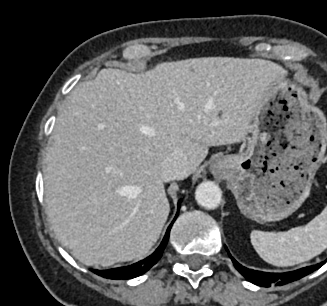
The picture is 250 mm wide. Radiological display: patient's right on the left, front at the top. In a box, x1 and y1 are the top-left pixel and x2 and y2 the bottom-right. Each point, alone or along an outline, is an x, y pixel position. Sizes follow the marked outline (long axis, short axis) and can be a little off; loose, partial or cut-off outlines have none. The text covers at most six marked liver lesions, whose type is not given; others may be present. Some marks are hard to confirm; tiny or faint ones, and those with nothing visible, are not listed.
CT of the upper abdomen with intravenous contrast, portal venous phase, axial image, soft-tissue window.
Description: Two focal liver lesions are marked on this slice. (1) Hypoattenuating focal lesion, 6 mm, in the left lobe, within x1=217 y1=111 x2=222 y2=118. (2) 3 mm hypoattenuating lesion in the left liver lobe, within x1=191 y1=68 x2=193 y2=71. Both are too small to characterize.
Summary: Multiple liver lesions in the left lobe, up to 6 mm here.